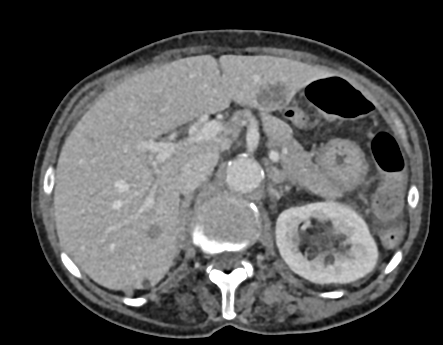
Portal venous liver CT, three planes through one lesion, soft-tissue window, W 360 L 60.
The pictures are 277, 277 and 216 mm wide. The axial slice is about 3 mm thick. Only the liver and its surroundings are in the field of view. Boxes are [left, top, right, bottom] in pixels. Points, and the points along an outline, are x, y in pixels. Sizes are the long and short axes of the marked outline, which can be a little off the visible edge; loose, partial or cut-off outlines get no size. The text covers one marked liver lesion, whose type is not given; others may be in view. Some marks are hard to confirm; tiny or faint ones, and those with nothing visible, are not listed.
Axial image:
An ovoid poorly enhancing, hypoattenuating focal lesion is seen in the left liver lobe; it measures about 21 x 15 mm on this slice. It is hypoattenuating to the liver parenchyma by about 55 HU (50 versus 105 HU). Position: [256, 82, 288, 107].
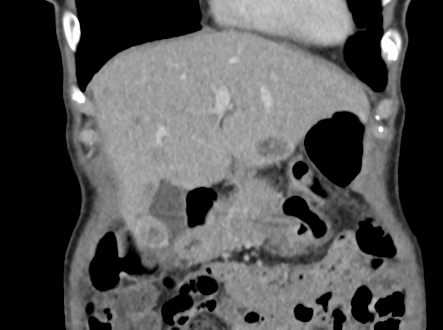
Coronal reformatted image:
20 x 14 mm. Its bounding box is [257, 136, 288, 157].
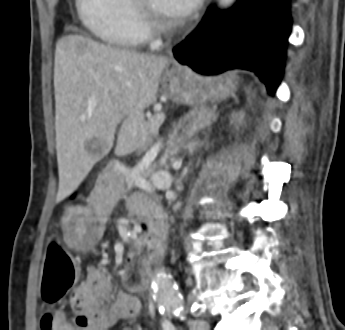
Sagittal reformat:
15 x 14 mm. Its bounding box is [84, 136, 107, 157].
IMPRESSION: The lesion spans 21 mm transverse, 16 mm anteroposterior and 14 mm craniocaudal, volume about 2.3 mL.